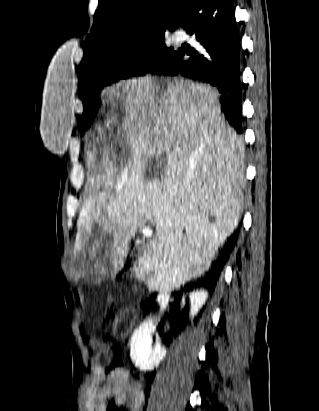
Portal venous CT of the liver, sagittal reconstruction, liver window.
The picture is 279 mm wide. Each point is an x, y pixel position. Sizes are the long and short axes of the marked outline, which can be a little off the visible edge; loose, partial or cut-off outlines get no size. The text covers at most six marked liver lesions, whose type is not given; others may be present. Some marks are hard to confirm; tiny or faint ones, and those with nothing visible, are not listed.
FINDINGS: There are at least six marked areas on this plane; they are parts of at least five liver lesions. (1a) Lobulated poorly enhancing, hypoattenuating part, 70 x 40 mm overall, in the liver, at (107, 138). (1b) Hypoattenuating part in the liver, at (99, 250). (2) Mildly hypoattenuating lesion in the liver, at (158, 98). (3) Poorly enhancing, hypoattenuating mass, 30 x 25 mm, in the liver, at (154, 164). (4) Hypoattenuating lesion, in the right hepatic lobe, at (151, 273). (5) 7 x 5 mm hypoattenuating lesion in the right hepatic lobe, at (212, 218). Lesion 5 is too small to characterize. Part 1a is hypoattenuating to the liver parenchyma by about 30 HU (55 versus 85 HU). It could be a cluster of lesions or two adjacent lesions that have merged.
Conclusion: Multiple liver lesions. All are hypoattenuating to the liver.